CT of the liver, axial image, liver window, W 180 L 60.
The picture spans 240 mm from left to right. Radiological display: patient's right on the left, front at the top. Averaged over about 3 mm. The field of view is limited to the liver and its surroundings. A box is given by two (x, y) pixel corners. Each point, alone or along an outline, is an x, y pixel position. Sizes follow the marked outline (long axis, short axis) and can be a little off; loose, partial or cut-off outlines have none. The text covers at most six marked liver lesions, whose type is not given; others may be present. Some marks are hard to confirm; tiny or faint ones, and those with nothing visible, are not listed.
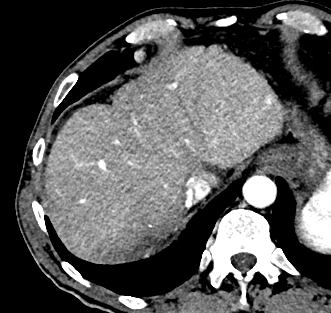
Description: Hyperattenuating lesion in the left lobe. It measures about 115 HU against about 85 HU in the liver around it. Location on the image: (269, 99).
IMPRESSION: Hyperattenuating lesion in the left lobe on this slice.